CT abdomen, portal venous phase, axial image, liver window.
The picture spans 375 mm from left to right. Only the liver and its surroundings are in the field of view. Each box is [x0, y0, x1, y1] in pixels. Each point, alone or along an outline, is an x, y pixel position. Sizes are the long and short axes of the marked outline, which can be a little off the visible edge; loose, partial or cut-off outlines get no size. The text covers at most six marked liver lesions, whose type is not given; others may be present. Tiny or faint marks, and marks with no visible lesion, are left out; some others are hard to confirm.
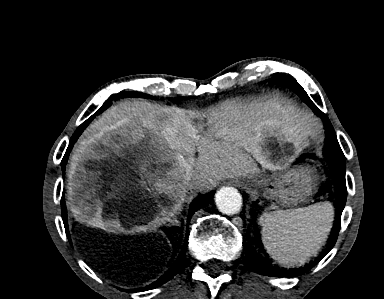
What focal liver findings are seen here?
Three focal liver lesions are marked on this slice. (1) Hypoattenuating mass lesion, 131 x 103 mm, mainly in the right lobe, within [73, 112, 185, 229]. (2) Hypoattenuating, poorly enhancing mass lesion, 41 x 31 mm, in the left hepatic lobe, within [259, 127, 295, 165]. (3) Hypoattenuating lesion in the left hepatic lobe, at (197, 121). It is larger on the slices below.
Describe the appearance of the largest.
Lesion 1 measures about 55 HU against about 95 HU in the liver around it. It enhances only in part, measuring from about 20 to 90 HU.